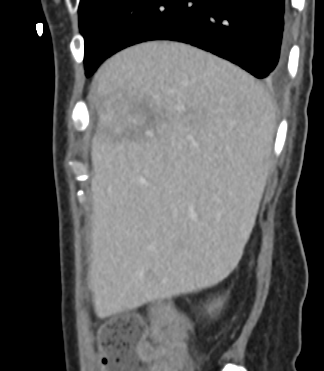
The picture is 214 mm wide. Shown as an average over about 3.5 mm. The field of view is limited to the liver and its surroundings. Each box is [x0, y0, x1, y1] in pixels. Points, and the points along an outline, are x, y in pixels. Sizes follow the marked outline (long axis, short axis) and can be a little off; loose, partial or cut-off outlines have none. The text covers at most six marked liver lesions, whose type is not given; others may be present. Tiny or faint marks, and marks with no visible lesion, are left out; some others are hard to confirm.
CT of the upper abdomen, portal venous phase, sagittal reformatted image, soft-tissue window.
- Findings: Two focal liver lesions are marked on this plane. (1) 5.2 x 3.7 cm hypoattenuating lesion in the right hepatic lobe, outline 119,86 132,89 133,91 140,92 141,94 150,95 155,104 167,112 167,122 164,123 154,134 151,134 145,140 141,141 111,141 103,137 99,132 101,115 95,105 94,97 95,95 107,94 112,89 118,88. (2) Hypoattenuating lesion in the right lobe, at (149, 272).
- Appearance: Lesion 1's attenuation is about 75 HU; the adjacent liver is about 100 HU.
- Impression: Multiple liver lesions in the right lobe, up to 5.2 cm here.